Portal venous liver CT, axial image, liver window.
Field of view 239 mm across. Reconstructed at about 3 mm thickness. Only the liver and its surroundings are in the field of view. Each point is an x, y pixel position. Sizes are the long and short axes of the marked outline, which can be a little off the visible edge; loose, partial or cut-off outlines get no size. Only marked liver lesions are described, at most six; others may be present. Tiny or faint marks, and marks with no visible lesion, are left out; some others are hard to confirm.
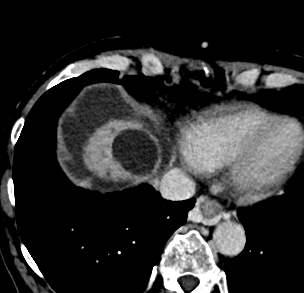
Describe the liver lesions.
A hypoattenuating focal lesion is seen in the liver; it measures about 3.9 x 3.2 cm on this slice.
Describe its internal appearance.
It measures about 10 HU against about 85 HU in the liver around it. It is well defined.